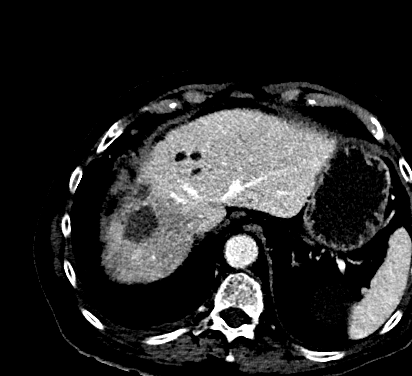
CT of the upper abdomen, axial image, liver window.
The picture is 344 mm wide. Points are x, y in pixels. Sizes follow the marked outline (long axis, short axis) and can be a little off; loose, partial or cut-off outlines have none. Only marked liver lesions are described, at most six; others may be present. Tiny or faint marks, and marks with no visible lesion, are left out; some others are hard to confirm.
Five marked liver lesions are seen on this slice. (1) Hypoattenuating lesion, 34 x 29 mm, in the liver, at (141, 224). (2) Hypoattenuating lesion, 9 x 7 mm, in the liver, at (180, 156). (3) 9 x 7 mm hypoattenuating lesion in the liver, at (195, 155). (4) Hypoattenuating lesion, 8 x 5 mm, in the liver, at (196, 171). (5) Hypoattenuating focal lesion in the liver, at (318, 177). Lesions 2, 3 and 4 are too small to characterize. Lesion 1 is hypoattenuating to the liver parenchyma by about 70 HU (60 versus 130 HU). Its margin is well defined.